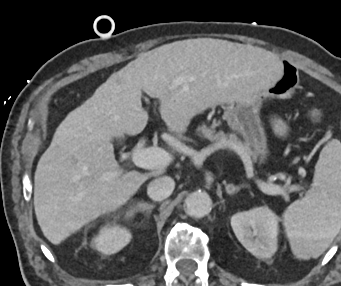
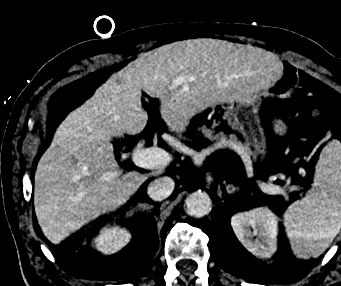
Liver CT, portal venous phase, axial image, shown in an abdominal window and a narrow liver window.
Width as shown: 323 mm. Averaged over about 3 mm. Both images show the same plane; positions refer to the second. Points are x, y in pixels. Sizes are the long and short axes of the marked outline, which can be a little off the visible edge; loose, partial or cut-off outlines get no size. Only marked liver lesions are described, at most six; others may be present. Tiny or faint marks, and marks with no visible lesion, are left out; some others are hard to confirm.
Two focal liver lesions are marked on this slice. (1) 0.6 x 0.4 cm hypoattenuating lesion in the right liver lobe, at (74, 160). (2) 0.5 cm hypoattenuating focal lesion in the liver, at (118, 80). Both are too small to characterize.